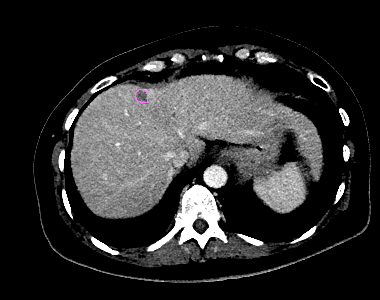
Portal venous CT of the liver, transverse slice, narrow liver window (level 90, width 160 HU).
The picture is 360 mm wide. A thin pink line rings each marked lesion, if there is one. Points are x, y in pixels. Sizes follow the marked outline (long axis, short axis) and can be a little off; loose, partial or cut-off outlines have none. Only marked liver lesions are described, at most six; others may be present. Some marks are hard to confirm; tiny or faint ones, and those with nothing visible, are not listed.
FINDINGS: A hypoattenuating lesion is seen in the liver; it measures about 13 x 10 mm on this slice. It measures about 70 HU against about 105 HU in the liver around it.
Summary: Hypoattenuating lesion in the liver, 1.3 cm on this slice.